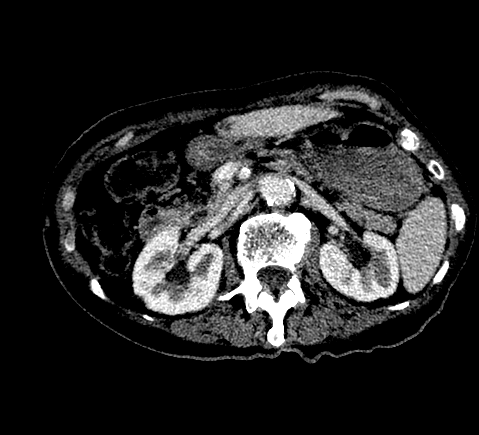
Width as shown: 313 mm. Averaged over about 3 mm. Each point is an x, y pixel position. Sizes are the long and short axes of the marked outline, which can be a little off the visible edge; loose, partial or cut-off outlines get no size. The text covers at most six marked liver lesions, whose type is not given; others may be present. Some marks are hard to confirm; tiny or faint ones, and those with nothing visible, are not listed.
CT of the upper abdomen with intravenous contrast, portal venous phase, axial image, liver window.
On this image: This slice shows a hypoattenuating lesion in the liver, subcapsular, about 0.8 cm. Location on the image: (225, 125).
Impression: Hypoattenuating lesion in the liver, up to 8 mm here.